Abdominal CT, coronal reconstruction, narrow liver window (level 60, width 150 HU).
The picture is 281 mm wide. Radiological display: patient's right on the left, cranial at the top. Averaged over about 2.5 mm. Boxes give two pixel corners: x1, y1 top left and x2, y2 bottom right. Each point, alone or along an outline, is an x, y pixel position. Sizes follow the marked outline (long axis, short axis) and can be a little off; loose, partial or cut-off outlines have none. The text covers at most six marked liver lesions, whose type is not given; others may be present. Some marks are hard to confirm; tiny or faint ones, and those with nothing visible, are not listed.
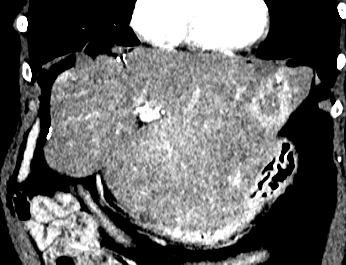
Two marked liver lesions are seen on this plane. (1) Lobulated heterogeneous mass in the liver, at (269, 103). (2) 13 by 8 mm oval hyperattenuating lesion in the liver, within x1=58 y1=70 x2=72 y2=80. Lesion 1's attenuation is heterogeneous, from about 55 to 110 HU. Its outline is notched, as when neighboring lesions touch.